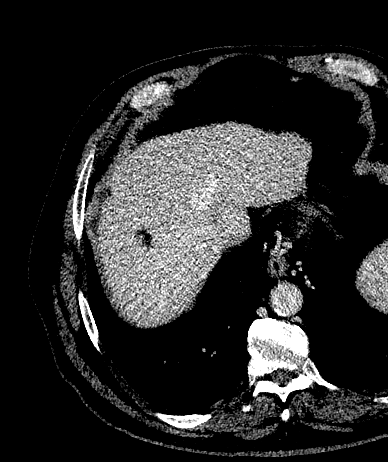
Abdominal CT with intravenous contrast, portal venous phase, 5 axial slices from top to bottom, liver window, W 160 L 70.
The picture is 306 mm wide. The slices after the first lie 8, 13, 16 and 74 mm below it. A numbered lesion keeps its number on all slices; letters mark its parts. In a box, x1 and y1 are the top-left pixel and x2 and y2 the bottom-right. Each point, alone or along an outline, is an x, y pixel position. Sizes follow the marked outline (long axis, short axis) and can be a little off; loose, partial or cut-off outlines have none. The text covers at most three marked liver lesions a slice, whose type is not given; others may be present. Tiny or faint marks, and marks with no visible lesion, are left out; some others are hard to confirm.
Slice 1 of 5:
(1) This slice shows an oval hypoattenuating focal lesion in the right liver lobe, about 15 by 10 mm. It is hypoattenuating to the liver parenchyma by about 80 HU (10 versus 90 HU). It is well circumscribed. It lies within x1=136 y1=231 x2=151 y2=246.
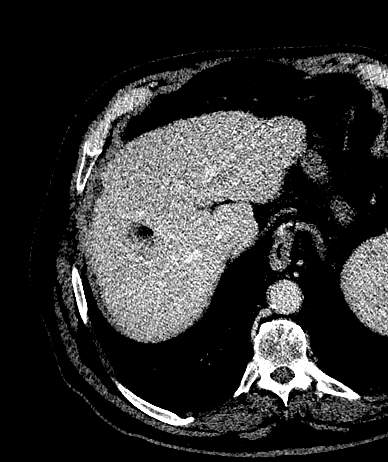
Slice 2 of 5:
(1) Hypoattenuating lesion in the right lobe, about 22 by 18 mm. It is hypoattenuating to the liver parenchyma by about 50 HU (40 versus 90 HU). It is heterogeneous. Position: x1=127 y1=226 x2=152 y2=248.
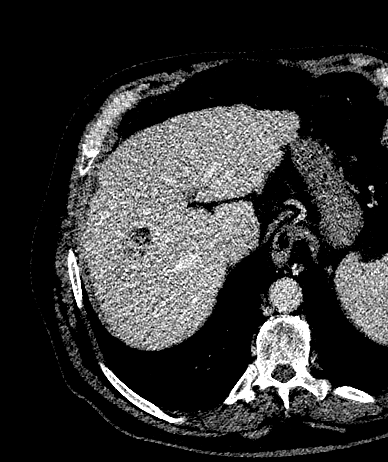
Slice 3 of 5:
Two focal liver lesions are marked on this slice. (1) 18 by 16 mm round hypoattenuating, poorly enhancing focal lesion in the right hepatic lobe, within x1=129 y1=227 x2=150 y2=245. (2) Hypoattenuating lesion, in the right hepatic lobe, at (142, 252). Lesion 1 is hypoattenuating to the liver parenchyma by about 50 HU (35 versus 85 HU).
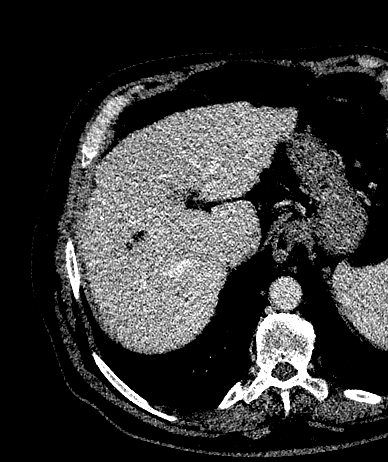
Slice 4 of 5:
Two focal liver lesions are marked on this slice. (1) Ovoid hypoattenuating lesion, in the right hepatic lobe, at (140, 236). It is larger on the slices above. (3) Hypoattenuating lesion in the right hepatic lobe, at (83, 205). Lesion 1 is hypoattenuating to the liver parenchyma by about 85 HU (5 versus 90 HU). It is well circumscribed.
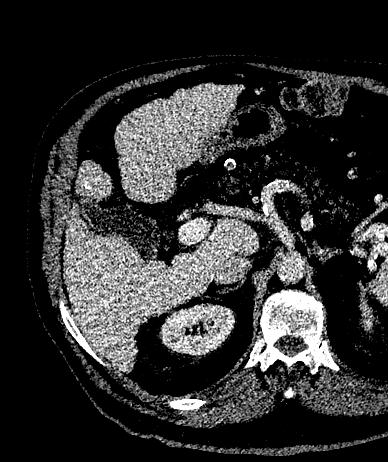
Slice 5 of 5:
No liver lesion is outlined on this slice. Liver attenuation is about 90 HU.
Impression: The scan holds three marked liver lesions in the right lobe. The largest spans 22 mm transverse, 19 mm anteroposterior and 21 mm craniocaudal, volume about 3.8 mL.